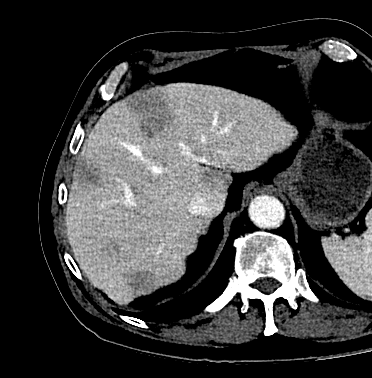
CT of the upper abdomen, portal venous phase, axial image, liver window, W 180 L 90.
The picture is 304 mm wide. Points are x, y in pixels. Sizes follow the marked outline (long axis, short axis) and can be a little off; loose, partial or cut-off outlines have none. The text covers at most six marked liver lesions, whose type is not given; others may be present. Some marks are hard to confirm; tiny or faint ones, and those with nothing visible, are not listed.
This slice shows three marked liver lesions. (1) 41 by 36 mm hypoattenuating mass mainly in the right lobe, at (155, 110). (2) 27 by 23 mm hypoattenuating lesion in the right lobe, at (88, 175). (3) Hypoattenuating lesion in the right lobe, toward the back, at (137, 279). Lesion 1 is hypoattenuating to the liver parenchyma by about 30 HU (85 versus 115 HU).